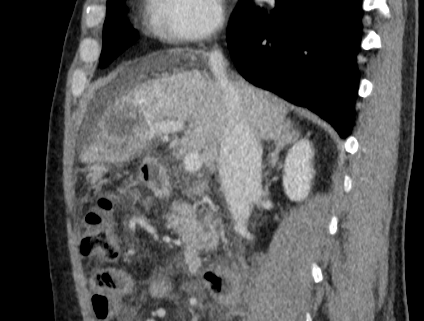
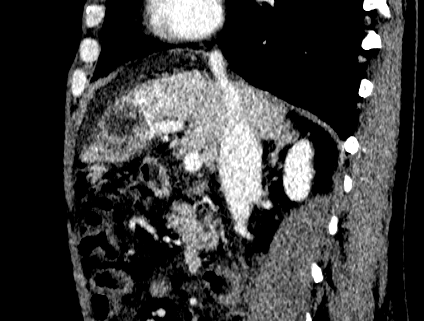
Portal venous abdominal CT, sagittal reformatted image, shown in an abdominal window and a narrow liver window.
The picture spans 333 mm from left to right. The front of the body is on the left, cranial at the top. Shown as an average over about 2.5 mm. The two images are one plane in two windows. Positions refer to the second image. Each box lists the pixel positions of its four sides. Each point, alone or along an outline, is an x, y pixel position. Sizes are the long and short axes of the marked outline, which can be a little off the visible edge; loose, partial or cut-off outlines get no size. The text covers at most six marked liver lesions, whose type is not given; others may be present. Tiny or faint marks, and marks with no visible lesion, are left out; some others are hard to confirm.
- Findings: Hypoattenuating mass in the left lobe, about 32 x 30 mm.
- Appearance: It is hypoattenuating to the liver parenchyma by about 50 HU (35 versus 85 HU). It is partially enhancing, ranging from about 15 to 70 HU.
- Position: left=104, top=102, right=143, bottom=140.
- Impression: Hypoattenuating mass in the left lobe, up to 3.2 cm here.